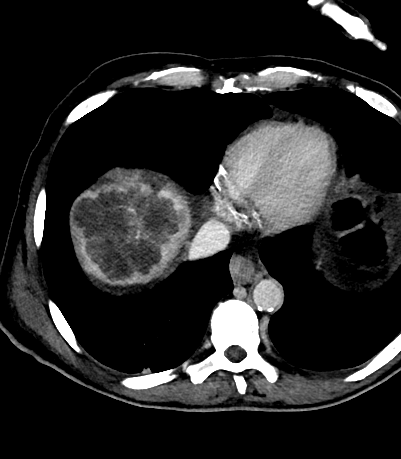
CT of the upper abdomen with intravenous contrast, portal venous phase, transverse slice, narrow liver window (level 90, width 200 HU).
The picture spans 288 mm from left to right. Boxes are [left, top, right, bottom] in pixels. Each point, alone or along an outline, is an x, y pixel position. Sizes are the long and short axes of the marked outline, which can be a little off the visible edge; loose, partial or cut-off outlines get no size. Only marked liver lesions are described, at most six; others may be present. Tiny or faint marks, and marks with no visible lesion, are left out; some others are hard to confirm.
Findings: Hypoattenuating, poorly enhancing lesion mostly in the right hepatic lobe, about 8.0 x 7.1 cm. Its attenuation is about 45 HU; the adjacent liver is about 90 HU. Its edge follows 148,177 161,181 157,195 171,201 181,214 178,230 160,246 160,259 147,273 134,273 122,279 109,278 86,251 83,232 72,220 74,206 80,199 102,192 133,188 149,191.
Impression: Hypoattenuating, poorly enhancing lesion, 8.0 cm, mostly in the right hepatic lobe.